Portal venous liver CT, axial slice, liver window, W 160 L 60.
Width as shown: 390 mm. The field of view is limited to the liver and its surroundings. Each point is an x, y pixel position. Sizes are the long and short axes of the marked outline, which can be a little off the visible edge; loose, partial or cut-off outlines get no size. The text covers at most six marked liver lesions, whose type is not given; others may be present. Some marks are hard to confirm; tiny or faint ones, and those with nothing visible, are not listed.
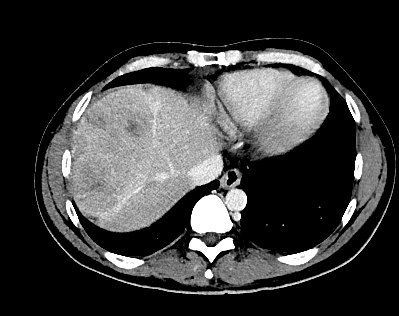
{"findings": "There is a nearly isoattenuating mass mostly in the right hepatic lobe, measuring about 124 by 80 mm.", "appearance": "It measures about 80 HU against about 85 HU in the liver around it.", "impression": "Nearly isoattenuating mass mostly in the right hepatic lobe, up to 12.4 cm here."}